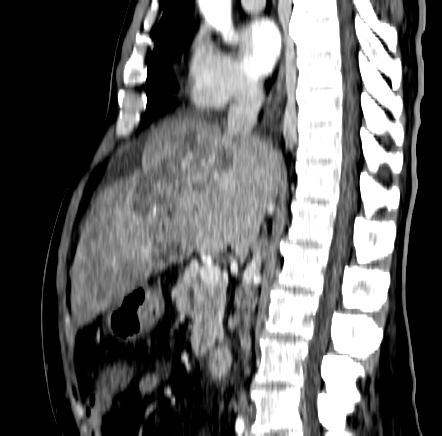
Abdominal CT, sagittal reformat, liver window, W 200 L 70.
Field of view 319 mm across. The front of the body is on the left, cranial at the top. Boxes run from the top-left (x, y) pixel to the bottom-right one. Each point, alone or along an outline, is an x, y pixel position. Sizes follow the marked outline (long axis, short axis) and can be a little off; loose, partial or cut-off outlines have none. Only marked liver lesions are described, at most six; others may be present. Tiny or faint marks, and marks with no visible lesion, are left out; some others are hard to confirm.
Findings: Two focal liver lesions are marked on this plane. (1) Large lobulated slightly hypoattenuating mass lesion mainly in the left lobe, at (200, 152). (2) Hypoattenuating lesion in the left hepatic lobe, at (162, 252). Lesion 1 is hypoattenuating to the liver parenchyma by about 15 HU (65 versus 80 HU). Its attenuation is heterogeneous, from about 40 to 95 HU. Its outline is notched, as when neighboring lesions touch.
IMPRESSION: Multiple liver lesions in the left lobe.